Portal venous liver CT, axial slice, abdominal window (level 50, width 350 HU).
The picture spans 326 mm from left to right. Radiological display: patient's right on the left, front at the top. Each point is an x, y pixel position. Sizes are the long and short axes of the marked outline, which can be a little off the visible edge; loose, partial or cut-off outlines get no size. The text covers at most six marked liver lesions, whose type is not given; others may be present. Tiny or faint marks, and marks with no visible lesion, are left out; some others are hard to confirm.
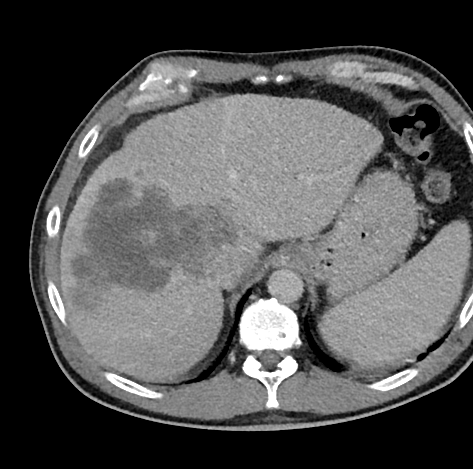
FINDINGS: A lobulated poorly enhancing, hypoattenuating mass lesion is seen mostly in the right hepatic lobe; it measures about 125 x 82 mm overall on this slice. It measures about 35 HU against about 85 HU in the liver around it. It could be a cluster of lesions or two adjacent lesions that have merged.
Impression: Lobulated poorly enhancing, hypoattenuating mass lesion, 12.5 cm, mostly in the right hepatic lobe.